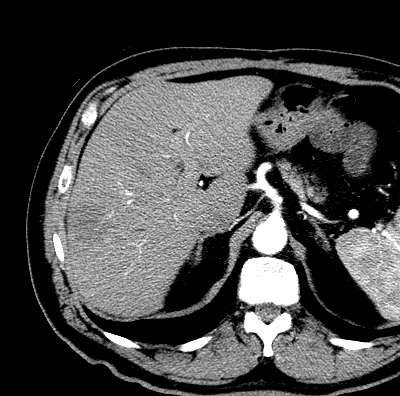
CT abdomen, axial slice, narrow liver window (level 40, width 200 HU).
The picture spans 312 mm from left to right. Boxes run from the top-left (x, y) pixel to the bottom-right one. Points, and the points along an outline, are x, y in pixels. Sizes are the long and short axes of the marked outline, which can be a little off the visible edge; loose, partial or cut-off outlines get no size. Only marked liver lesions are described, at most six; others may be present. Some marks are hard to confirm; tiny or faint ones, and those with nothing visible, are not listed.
Rounded faintly hypoattenuating lesion in the right liver lobe, about 34 by 32 mm. It measures about 45 HU against about 60 HU in the liver around it. It lies within (69, 203) to (111, 242).